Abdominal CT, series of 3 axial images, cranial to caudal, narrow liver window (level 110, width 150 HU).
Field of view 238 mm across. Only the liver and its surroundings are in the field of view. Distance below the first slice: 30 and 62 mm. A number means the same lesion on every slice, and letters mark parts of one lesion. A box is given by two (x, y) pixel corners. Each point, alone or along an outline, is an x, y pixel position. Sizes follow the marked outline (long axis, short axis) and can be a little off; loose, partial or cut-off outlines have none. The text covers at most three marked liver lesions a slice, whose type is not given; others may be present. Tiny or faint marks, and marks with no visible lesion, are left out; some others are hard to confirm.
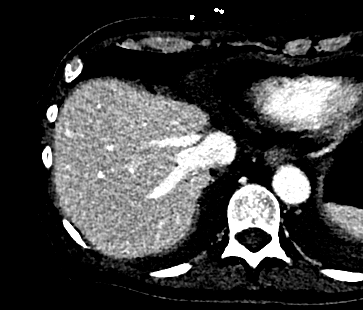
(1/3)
No marked lesion here. The liver measures about 125 HU.
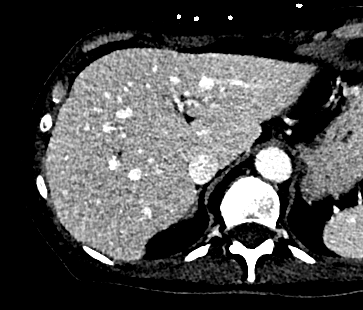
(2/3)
No marked lesion here. Liver attenuation is about 130 HU.
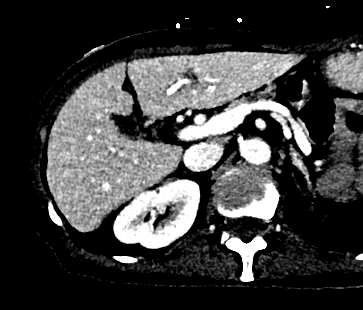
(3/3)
(1) There is an oval hypoattenuating focal lesion in the liver, measuring about 1.0 x 0.6 cm. Location on the image: (185, 72)-(197, 84).
IMPRESSION: The scan holds one marked liver lesion.